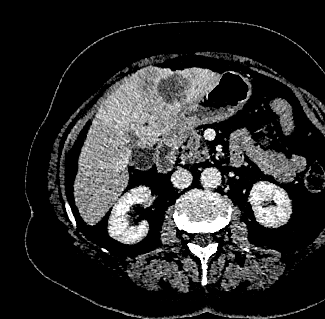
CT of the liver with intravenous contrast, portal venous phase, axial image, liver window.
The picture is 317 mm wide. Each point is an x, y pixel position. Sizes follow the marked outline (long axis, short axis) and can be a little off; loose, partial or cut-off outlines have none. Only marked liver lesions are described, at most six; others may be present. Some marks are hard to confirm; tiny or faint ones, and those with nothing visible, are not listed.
On this image: Two marked liver lesions are seen on this slice. (1) Poorly enhancing, hypoattenuating mass, mostly in the left hepatic lobe, at (172, 89). (2) 16 by 11 mm ovoid hypoattenuating, poorly enhancing lesion in the right hepatic lobe, at (133, 139). Lesion 1 is hypoattenuating to the liver parenchyma by about 35 HU (45 versus 80 HU). It could be a cluster of lesions or two adjacent lesions that have merged.
Summary: Multiple liver lesions in both lobes.